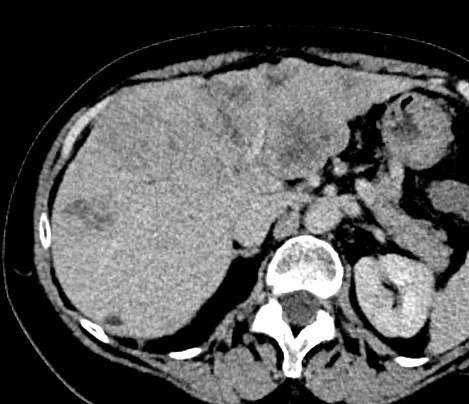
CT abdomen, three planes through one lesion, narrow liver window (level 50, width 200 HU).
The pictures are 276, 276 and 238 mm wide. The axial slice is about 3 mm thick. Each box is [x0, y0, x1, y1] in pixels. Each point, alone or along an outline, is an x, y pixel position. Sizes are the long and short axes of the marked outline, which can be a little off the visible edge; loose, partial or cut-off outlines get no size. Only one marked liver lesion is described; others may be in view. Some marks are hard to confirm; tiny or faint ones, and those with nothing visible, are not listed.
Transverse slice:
There is an ovoid hypoattenuating mass in the right hepatic lobe, measuring about 32 by 20 mm. It measures about 50 HU against about 80 HU in the liver around it. Position: [61, 197, 113, 231].
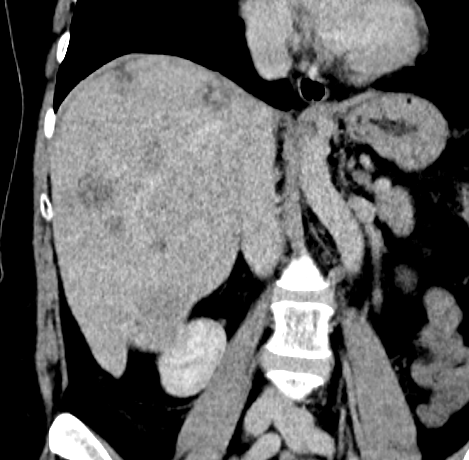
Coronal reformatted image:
Location on the image: (91, 192).
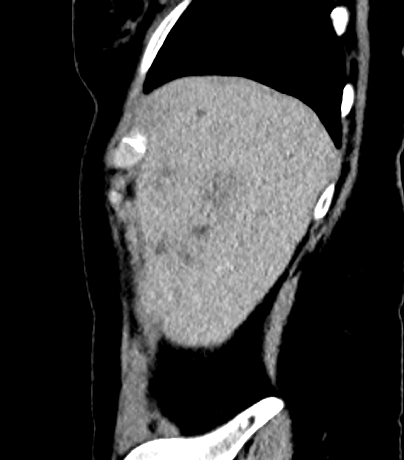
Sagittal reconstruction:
It lies at (215, 192).
IMPRESSION: Ovoid hypoattenuating mass in the right hepatic lobe.